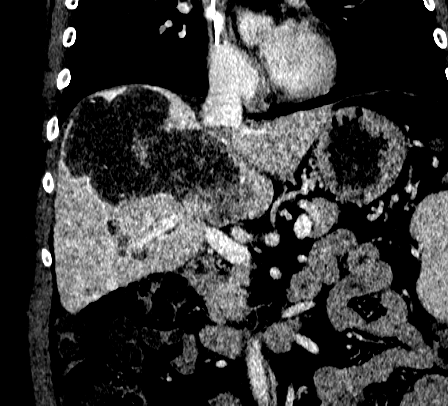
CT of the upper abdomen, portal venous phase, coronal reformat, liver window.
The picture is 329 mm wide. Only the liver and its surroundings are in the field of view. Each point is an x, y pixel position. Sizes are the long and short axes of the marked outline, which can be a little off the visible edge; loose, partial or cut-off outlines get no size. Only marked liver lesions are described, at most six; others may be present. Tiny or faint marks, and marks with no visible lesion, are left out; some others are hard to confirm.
Findings: One marked liver lesion appears as at least three separate parts on this plane. (1a) Hypoattenuating part, 146 x 89 mm overall, mostly in the right hepatic lobe, at (123, 144). (1b) Poorly enhancing, hypoattenuating part, 11 x 9 mm, in the right lobe, at (112, 226). (1c) Hypoattenuating part, 8 x 6 mm, in the right lobe, at (141, 255). Part 1a's attenuation is about 35 HU; the adjacent liver is about 115 HU. It enhances only in part. It could be a cluster of lesions or two adjacent lesions that have merged.